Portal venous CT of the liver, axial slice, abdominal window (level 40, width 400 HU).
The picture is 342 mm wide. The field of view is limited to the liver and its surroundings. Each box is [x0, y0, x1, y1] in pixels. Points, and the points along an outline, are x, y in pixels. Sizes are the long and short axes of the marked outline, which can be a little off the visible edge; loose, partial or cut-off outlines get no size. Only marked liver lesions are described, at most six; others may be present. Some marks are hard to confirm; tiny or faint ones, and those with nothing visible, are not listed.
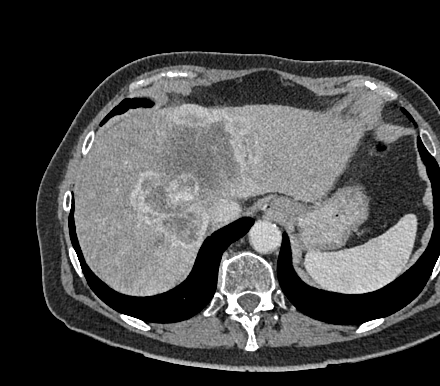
On this image: A heterogeneously enhancing lesion is seen in the liver; it measures about 108 by 73 mm overall on this slice. It is partially enhancing, ranging from about 20 to 125 HU. Its outline is notched, as when neighboring lesions touch. Position: [132, 108, 261, 243].
Conclusion: Heterogeneously enhancing lesion, 10.8 cm, in the liver.